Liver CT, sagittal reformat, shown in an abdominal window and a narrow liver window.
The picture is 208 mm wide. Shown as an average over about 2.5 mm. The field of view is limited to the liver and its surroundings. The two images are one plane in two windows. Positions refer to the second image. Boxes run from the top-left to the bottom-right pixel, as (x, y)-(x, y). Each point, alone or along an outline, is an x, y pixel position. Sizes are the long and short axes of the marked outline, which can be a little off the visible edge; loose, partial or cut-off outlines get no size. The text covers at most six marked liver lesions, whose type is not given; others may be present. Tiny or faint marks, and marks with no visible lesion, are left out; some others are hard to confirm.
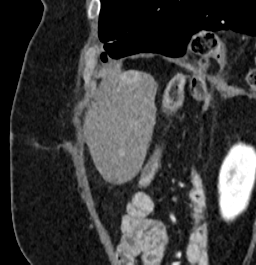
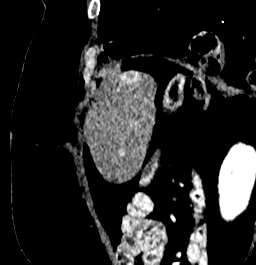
{"findings": "There is an oval hyperattenuating focal lesion in the liver, measuring about 1.5 x 0.9 cm.", "appearance": "It is hyperattenuating to the liver parenchyma by about 30 HU (90 versus 60 HU).", "position": "Its outline runs through (128, 70) (135, 70) (139, 74) (139, 79) (123, 80) (122, 75).", "impression": "Oval hyperattenuating focal lesion in the liver, up to 1.5 cm here."}